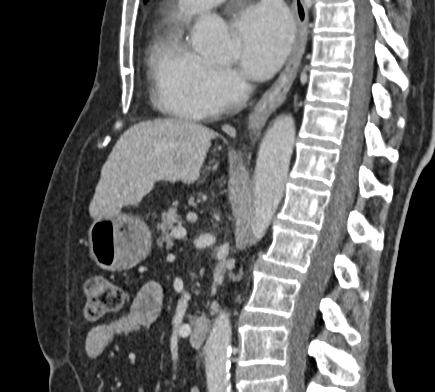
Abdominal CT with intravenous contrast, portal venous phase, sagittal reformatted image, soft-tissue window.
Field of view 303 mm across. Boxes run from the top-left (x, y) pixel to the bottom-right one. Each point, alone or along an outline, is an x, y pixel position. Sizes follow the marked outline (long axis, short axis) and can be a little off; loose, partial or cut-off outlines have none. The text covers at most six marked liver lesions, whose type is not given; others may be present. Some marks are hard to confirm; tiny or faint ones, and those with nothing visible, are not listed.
{"findings": "Rounded hypoattenuating lesion in the left liver lobe, about 11 by 10 mm.", "appearance": "Its attenuation is about 70 HU; the adjacent liver is about 95 HU.", "position": "177,151 183,152 185,155 185,160 181,165 175,165 173,162 173,153.", "impression": "Rounded hypoattenuating lesion in the left liver lobe, up to 1.1 cm here."}